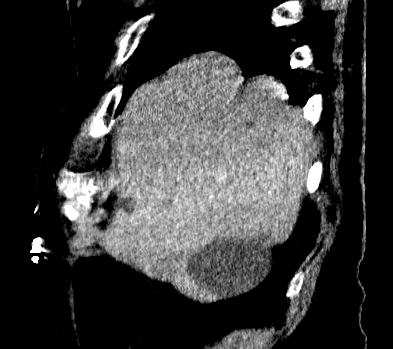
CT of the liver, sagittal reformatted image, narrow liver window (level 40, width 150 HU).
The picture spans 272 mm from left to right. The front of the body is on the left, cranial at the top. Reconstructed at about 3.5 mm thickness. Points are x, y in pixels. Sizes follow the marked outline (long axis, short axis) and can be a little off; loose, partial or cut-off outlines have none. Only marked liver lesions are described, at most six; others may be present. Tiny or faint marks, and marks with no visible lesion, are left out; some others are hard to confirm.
On this image: At least two marked liver lesions are seen on this plane. (1) 57 x 42 mm ovoid hypoattenuating focal lesion in the right hepatic lobe, at (229, 266). (2) 12 x 10 mm rounded hypoattenuating lesion in the right lobe, toward the front, at (126, 204). Lesion 1 is hypoattenuating to the liver parenchyma by about 40 HU (15 versus 55 HU).
Conclusion: Multiple liver lesions in the right lobe, up to 5.7 cm here.